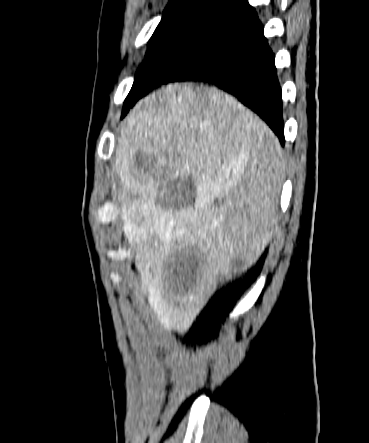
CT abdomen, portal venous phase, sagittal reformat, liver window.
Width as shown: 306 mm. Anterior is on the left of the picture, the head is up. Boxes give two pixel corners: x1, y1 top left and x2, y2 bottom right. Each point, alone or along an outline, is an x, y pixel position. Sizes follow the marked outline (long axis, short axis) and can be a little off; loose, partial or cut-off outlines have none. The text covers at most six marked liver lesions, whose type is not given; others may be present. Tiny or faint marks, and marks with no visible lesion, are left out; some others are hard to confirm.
- Findings: Three marked liver lesions are seen on this plane. (1) Large heterogeneously enhancing mass lesion, in the right lobe, at (188, 140). (2) Hypoattenuating, poorly enhancing mass, in the right liver lobe, at (184, 269). (3) Ovoid hypoattenuating, poorly enhancing lesion, 15 x 11 mm, in the right liver lobe, within x1=231 y1=255 x2=245 y2=269.
- Appearance: Lesion 1's values run from about 50 to 100 HU.
- Impression: Multiple liver lesions in the right lobe.